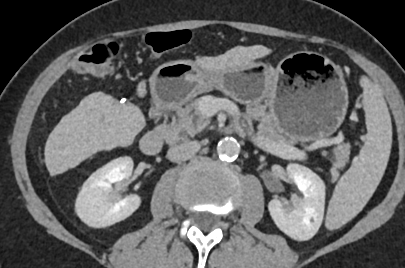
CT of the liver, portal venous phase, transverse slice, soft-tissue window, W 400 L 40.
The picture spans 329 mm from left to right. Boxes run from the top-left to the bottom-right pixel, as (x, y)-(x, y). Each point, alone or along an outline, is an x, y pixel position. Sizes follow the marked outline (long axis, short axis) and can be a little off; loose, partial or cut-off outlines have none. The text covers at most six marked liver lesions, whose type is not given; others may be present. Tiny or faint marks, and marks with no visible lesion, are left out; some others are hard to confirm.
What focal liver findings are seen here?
This slice shows a hypoattenuating focal lesion in the right hepatic lobe, about 6 x 4 mm. At this size it is too small to characterize.
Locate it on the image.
Location on the image: (100, 115)-(104, 121).